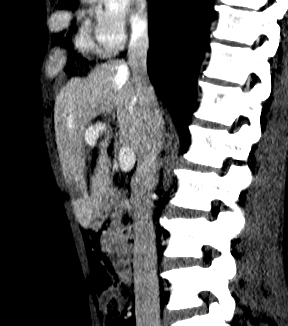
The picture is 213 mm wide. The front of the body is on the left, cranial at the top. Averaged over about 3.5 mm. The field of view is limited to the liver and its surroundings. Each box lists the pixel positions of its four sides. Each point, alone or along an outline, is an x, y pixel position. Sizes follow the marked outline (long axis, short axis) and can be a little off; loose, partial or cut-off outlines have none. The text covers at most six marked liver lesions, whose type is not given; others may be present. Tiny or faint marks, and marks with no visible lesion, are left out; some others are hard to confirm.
Portal venous liver CT, sagittal reformat, liver window.
FINDINGS: A hypoattenuating lesion is seen in the left liver lobe. It is hypoattenuating to the liver parenchyma by about 35 HU (80 versus 115 HU). Position: (73, 190).
IMPRESSION: Hypoattenuating lesion in the left liver lobe.